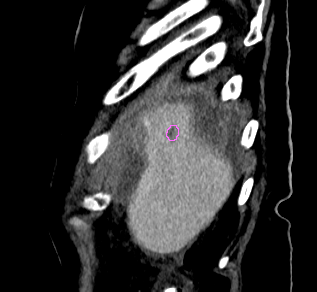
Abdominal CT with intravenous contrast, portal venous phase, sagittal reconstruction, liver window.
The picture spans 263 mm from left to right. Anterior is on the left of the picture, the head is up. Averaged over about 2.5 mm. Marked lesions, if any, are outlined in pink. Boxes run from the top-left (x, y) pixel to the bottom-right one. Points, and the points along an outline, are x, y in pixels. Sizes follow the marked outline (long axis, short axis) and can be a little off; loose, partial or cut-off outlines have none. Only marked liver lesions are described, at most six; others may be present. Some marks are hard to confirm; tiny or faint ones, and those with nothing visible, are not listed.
{"findings": "Oval poorly enhancing, hypoattenuating lesion in the right liver lobe, about 12 x 9 mm.", "appearance": "Its attenuation is about 50 HU; the adjacent liver is about 90 HU.", "impression": "Oval poorly enhancing, hypoattenuating lesion in the right liver lobe, up to 1.2 cm here."}